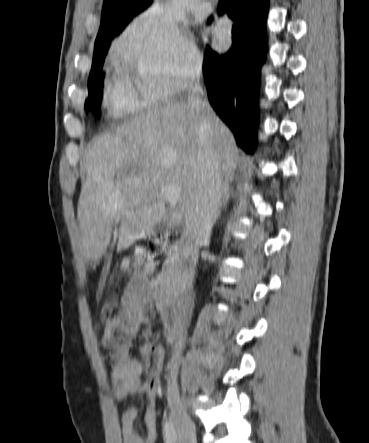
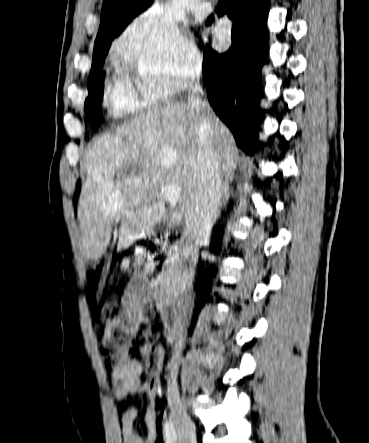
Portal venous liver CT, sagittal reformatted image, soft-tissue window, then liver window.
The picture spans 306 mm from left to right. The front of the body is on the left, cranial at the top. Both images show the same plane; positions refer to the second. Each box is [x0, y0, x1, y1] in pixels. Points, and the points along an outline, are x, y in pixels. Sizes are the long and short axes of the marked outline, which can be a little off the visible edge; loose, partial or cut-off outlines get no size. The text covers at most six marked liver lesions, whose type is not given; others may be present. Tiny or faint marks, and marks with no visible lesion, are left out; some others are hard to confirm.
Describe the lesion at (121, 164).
Large lesion mostly in the left hepatic lobe. It may consist of adjoining lesions.
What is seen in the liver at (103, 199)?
Hyperattenuating lesion in the left liver lobe. It is hyperattenuating to the liver parenchyma by about 20 HU (110 versus 90 HU).